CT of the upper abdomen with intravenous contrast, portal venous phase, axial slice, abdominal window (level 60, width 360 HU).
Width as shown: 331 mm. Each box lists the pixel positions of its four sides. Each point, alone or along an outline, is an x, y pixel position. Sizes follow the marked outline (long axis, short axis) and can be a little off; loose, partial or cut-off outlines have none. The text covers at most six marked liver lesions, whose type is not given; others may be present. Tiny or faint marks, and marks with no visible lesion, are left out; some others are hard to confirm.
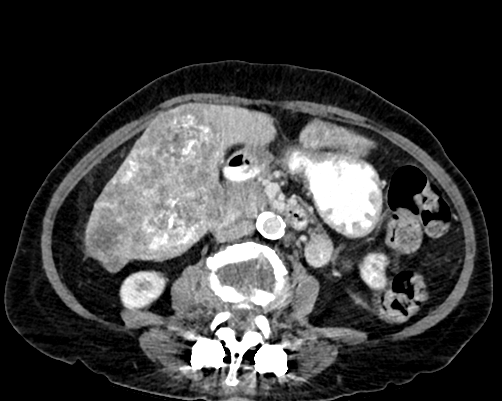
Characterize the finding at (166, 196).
Large lesion with heterogeneous contrast enhancement mostly in the right hepatic lobe, abutting the liver capsule. Its values run from about 70 to 190 HU.
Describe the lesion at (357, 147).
Hypoattenuating lesion in the left liver lobe. This slice passes near its lower end.